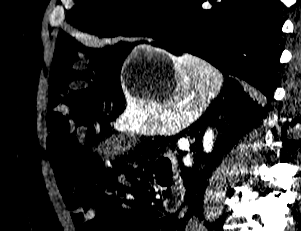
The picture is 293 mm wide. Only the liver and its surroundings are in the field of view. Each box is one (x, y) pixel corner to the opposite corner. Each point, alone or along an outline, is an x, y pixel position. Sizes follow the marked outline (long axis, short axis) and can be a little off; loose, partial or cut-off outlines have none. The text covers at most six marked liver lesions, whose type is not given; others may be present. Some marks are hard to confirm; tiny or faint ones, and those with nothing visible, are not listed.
Abdominal CT, portal venous phase, sagittal reformat, liver window, W 160 L 80.
On this image: There is a hypoattenuating mass in the liver, abutting the liver capsule, measuring about 62 by 52 mm. Its attenuation is about 25 HU; the adjacent liver is about 115 HU. Outline: 140,46 148,46 165,52 173,63 173,68 175,74 175,87 171,99 166,103 160,104 154,101 146,101 135,98 128,92 128,90 124,84 123,71 125,65 130,58 133,51 137,47.
Summary: Hypoattenuating mass, 6.2 cm, in the liver.